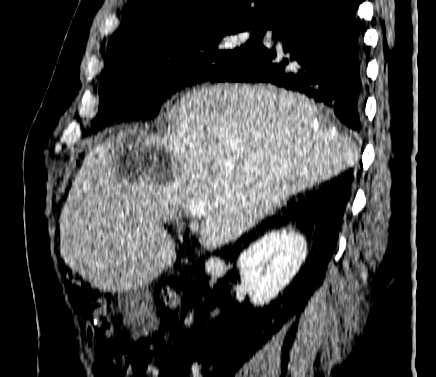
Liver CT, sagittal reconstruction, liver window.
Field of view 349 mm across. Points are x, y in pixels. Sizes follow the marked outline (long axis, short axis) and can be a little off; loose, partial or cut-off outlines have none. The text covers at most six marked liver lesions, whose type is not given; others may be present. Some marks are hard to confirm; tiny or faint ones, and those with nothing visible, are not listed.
FINDINGS: This plane shows two marked areas that join into one lesion outside it. (1a) Hypoattenuating part, 54 by 40 mm, in the liver, at (135, 158). (1b) Hypoattenuating part, in the liver, at (166, 123). Part 1a's attenuation is about 20 HU; the adjacent liver is about 65 HU.